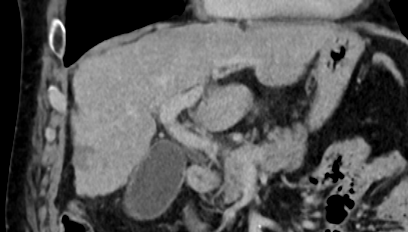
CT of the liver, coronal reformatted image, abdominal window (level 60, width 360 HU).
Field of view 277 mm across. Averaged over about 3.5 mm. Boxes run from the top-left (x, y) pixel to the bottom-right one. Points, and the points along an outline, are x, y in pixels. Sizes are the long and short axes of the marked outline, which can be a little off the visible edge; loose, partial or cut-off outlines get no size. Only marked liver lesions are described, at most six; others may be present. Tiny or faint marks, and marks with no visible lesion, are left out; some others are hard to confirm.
Description: There is a hypoattenuating lesion in the right lobe, subcapsular. It is hypoattenuating to the liver parenchyma by about 30 HU (65 versus 95 HU). Location on the image: (86, 154).
Summary: Hypoattenuating lesion in the right lobe on this plane.